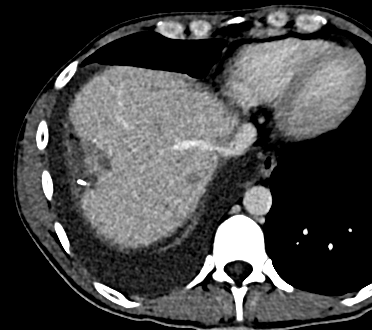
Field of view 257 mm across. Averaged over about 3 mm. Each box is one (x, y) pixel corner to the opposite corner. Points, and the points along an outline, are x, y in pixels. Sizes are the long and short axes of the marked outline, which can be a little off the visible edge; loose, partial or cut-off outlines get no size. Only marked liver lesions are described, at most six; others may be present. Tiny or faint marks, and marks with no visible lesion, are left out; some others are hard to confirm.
CT abdomen with intravenous contrast, portal venous phase, axial image, liver window, W 180 L 90.
This slice shows a rounded hypoattenuating focal lesion in the liver, about 10 x 9 mm. It measures about 80 HU against about 105 HU in the liver around it. Its edge follows 193,172 196,173 200,179 198,182 191,184 186,180 186,177.